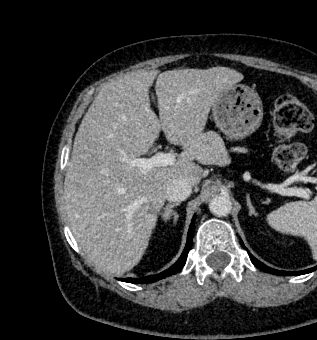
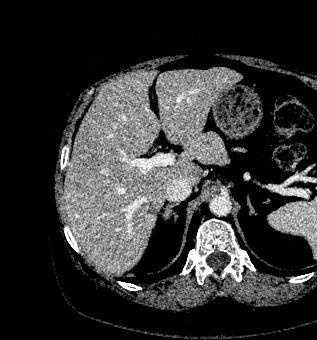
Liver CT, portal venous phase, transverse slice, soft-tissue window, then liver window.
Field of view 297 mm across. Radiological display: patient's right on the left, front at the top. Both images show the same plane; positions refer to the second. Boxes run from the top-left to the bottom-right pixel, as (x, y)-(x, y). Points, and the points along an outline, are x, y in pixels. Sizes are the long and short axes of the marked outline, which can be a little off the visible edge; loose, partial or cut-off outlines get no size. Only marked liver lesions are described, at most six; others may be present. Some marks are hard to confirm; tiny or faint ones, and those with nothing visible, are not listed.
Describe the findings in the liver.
There is a hypoattenuating lesion in the right lobe.
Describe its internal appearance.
Its attenuation is about 70 HU; the adjacent liver is about 95 HU.
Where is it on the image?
Location on the image: (154, 208).